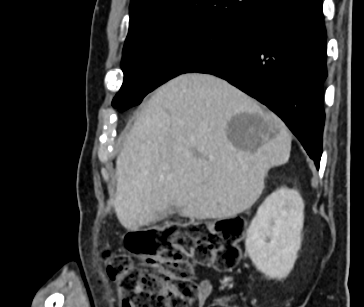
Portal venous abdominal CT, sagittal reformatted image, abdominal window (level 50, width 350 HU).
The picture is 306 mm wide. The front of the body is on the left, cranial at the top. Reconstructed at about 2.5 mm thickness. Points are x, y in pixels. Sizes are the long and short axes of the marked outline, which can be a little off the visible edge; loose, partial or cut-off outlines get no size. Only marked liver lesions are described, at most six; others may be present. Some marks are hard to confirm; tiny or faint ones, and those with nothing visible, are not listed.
Findings: There is a hypoattenuating, poorly enhancing lesion in the right lobe, toward the back, measuring about 44 x 35 mm. Its attenuation is about 45 HU; the adjacent liver is about 95 HU.
Conclusion: Hypoattenuating, poorly enhancing lesion in the right lobe, up to 4.4 cm here.